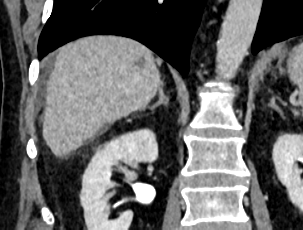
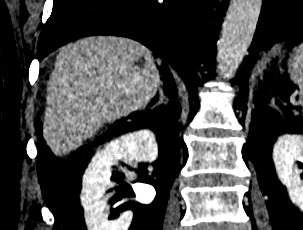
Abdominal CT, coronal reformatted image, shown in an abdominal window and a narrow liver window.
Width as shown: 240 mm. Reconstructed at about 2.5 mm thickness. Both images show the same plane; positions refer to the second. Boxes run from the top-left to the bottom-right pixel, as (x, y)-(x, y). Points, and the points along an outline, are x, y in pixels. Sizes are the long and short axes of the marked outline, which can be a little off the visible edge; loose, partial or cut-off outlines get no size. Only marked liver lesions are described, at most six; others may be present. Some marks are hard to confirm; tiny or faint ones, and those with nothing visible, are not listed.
There is a hypoattenuating lesion in the right lobe, measuring about 11 x 10 mm. It measures about 40 HU against about 100 HU in the liver around it. Its margin is well defined. It lies within (134, 55)-(146, 67).